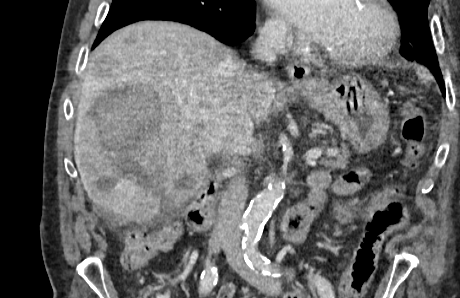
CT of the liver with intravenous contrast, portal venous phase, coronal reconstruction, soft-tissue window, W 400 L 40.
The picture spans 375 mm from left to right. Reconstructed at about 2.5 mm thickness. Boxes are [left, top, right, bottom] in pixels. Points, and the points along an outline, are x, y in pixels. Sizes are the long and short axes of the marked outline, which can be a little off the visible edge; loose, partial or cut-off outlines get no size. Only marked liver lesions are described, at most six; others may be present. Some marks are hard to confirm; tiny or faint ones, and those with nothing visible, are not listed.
Findings: Three focal liver lesions are marked on this plane. (1) Large hypoattenuating mass, in the right liver lobe, at (136, 161). (2) Round hypoattenuating focal lesion, 23 x 20 mm, in the right liver lobe, outline 102,54 112,55 117,60 116,68 113,70 112,75 109,76 108,78 101,78 100,76 95,75 91,68 93,60 97,56. (3) 11 x 9 mm hypoattenuating focal lesion in the right liver lobe, outline 131,32 136,34 137,40 134,43 127,43 125,39. Lesion 1's attenuation is about 70 HU; the adjacent liver is about 105 HU. It is partially enhancing, ranging from about 25 to 110 HU.
IMPRESSION: Multiple liver lesions in the right lobe. All are hypoattenuating to the liver.